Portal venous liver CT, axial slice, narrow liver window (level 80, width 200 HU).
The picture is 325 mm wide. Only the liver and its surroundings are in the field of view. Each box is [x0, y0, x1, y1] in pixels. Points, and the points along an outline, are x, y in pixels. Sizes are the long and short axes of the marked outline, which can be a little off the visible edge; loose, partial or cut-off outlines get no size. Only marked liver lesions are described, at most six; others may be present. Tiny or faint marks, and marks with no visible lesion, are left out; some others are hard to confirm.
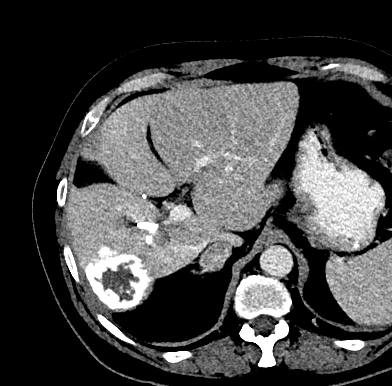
On this image: This slice shows two marked areas that join into one lesion outside it. (1a) Round heterogeneous part, 5.5 x 4.9 cm, in the right hepatic lobe, posteriorly, within [87, 249, 150, 309]. (1b) Hypoattenuating part in the right liver lobe, at (163, 239). A markedly hyperattenuating focus of over 300 HU lies within part 1a at (92, 271).